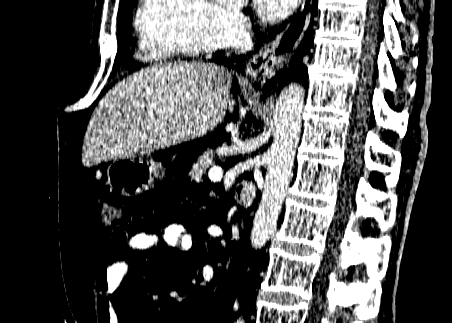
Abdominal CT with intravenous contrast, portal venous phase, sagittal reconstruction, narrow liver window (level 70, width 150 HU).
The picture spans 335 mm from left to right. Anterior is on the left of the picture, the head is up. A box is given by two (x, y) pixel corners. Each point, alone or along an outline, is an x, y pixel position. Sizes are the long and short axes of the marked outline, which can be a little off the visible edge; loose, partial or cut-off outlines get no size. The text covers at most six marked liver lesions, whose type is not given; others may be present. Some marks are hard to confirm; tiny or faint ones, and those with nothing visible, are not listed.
Rounded faintly hypoattenuating lesion in the left lobe, about 1.6 x 1.4 cm. It is hypoattenuating to the liver parenchyma by about 15 HU (70 versus 85 HU). Outline: (217, 71) (222, 71) (223, 73) (225, 73) (227, 77) (227, 84) (223, 88) (213, 90) (210, 86) (210, 79) (212, 75).